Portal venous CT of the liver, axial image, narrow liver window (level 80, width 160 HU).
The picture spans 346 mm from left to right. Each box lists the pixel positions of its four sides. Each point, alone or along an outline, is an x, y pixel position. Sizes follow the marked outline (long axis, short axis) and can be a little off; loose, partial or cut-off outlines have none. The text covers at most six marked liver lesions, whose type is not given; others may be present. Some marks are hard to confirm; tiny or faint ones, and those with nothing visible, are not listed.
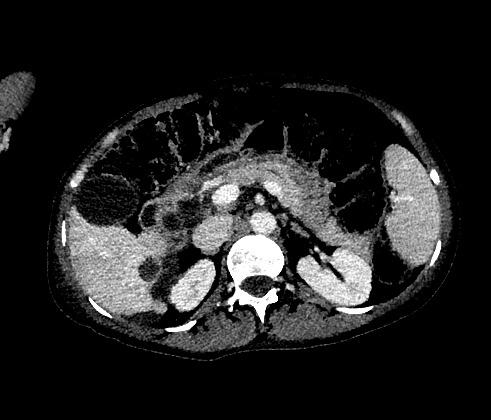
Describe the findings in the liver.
There is a hypoattenuating lesion in the right lobe, posteriorly, measuring about 17 by 14 mm.
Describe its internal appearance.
It measures about 30 HU against about 115 HU in the liver around it.
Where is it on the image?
Outline: (148, 258) (152, 258) (157, 262) (158, 270) (152, 279) (144, 280) (139, 274) (139, 266).